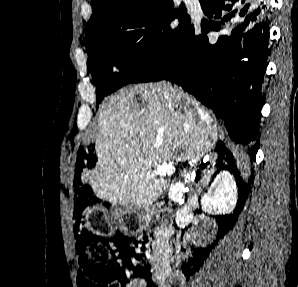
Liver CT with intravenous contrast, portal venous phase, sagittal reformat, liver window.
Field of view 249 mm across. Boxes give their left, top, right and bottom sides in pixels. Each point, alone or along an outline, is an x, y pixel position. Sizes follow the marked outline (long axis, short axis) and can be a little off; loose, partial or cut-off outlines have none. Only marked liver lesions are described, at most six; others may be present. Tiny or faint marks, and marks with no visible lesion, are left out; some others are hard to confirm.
Three focal liver lesions are marked on this plane. (1) Hypoattenuating lesion, mostly in the right hepatic lobe, at (185, 105). (2) 1.4 x 1.2 cm round hypoattenuating, poorly enhancing lesion in the liver, within left=132, top=94, right=146, bottom=109. (3) Rounded poorly enhancing, hypoattenuating focal lesion, 1.0 x 1.0 cm, in the liver, within left=174, top=146, right=185, bottom=156. Lesion 1's attenuation is about 70 HU; the adjacent liver is about 90 HU.